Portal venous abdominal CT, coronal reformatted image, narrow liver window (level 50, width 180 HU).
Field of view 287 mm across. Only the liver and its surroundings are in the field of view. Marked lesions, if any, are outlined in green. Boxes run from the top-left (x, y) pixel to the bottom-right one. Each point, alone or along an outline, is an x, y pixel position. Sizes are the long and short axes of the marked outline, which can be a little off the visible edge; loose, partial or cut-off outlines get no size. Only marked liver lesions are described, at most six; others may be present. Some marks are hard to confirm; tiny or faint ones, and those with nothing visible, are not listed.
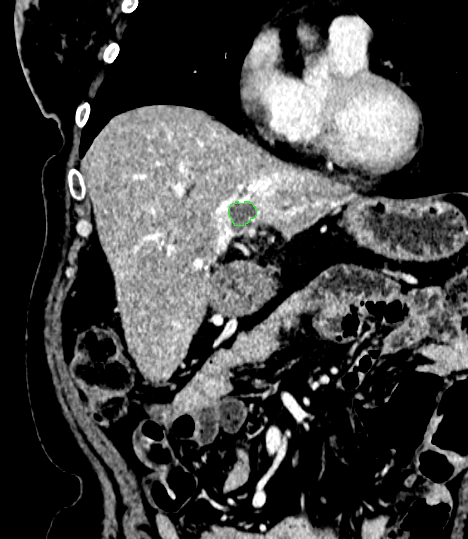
{"findings": "This plane shows a hypoattenuating lesion in the liver, about 1.6 x 1.4 cm.", "appearance": "It is hypoattenuating to the liver parenchyma by about 60 HU (35 versus 95 HU). It is well circumscribed.", "impression": "Hypoattenuating lesion, 1.6 cm, in the liver."}